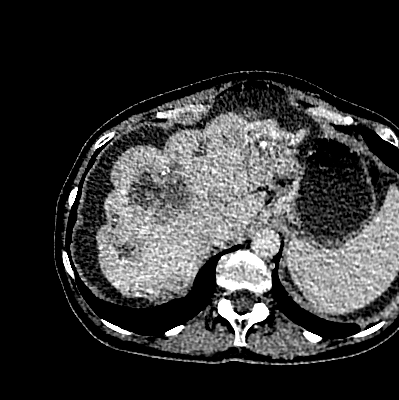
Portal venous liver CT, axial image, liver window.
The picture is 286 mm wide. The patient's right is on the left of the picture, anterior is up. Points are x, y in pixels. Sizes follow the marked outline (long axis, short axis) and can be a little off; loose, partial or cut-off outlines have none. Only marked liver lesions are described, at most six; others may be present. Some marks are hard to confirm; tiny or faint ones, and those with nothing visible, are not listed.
{"findings": "This slice shows at least four marked liver lesions. (1) Hypoattenuating mass mostly in the right hepatic lobe, at (158, 190). (2) Hypoattenuating, poorly enhancing lesion, 1.4 x 1.1 cm, in the right hepatic lobe, at (124, 251). (3) Hypoattenuating focal lesion, 0.8 x 0.5 cm, in the right lobe, at (113, 222). (4) Hypoattenuating focal lesion in the liver, at (202, 145). It is larger on the slices above. At this size, lesion 3 is too small to characterize.", "appearance": "Lesion 1 measures about 65 HU against about 95 HU in the liver around it. It is partially enhancing, ranging from about 30 to 100 HU.", "impression": "Multiple liver lesions. All are hypoattenuating to the liver."}